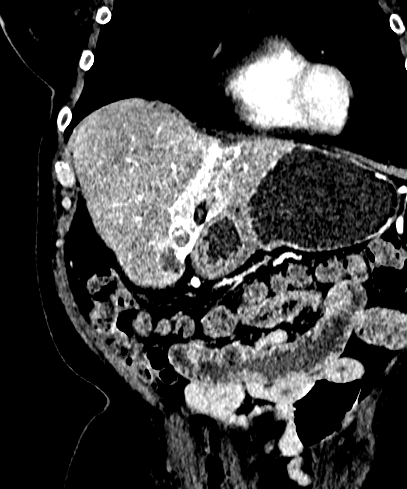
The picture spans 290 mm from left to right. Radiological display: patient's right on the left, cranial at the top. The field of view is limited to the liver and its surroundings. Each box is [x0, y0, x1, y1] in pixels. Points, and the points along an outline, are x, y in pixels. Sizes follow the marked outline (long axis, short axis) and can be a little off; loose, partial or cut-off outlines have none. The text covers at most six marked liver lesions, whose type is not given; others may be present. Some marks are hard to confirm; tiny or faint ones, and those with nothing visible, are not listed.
Portal venous liver CT, coronal reformatted image, narrow liver window (level 60, width 160 HU).
{"findings": "This plane shows two marked areas that join into one lesion outside it. (1a) Part with heterogeneous contrast enhancement, in the liver, at (183, 234). (1b) 1.8 x 1.3 cm oval hypoattenuating, poorly enhancing part in the liver, within [160, 249, 180, 272]."}